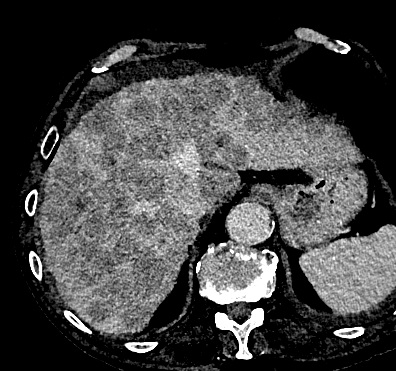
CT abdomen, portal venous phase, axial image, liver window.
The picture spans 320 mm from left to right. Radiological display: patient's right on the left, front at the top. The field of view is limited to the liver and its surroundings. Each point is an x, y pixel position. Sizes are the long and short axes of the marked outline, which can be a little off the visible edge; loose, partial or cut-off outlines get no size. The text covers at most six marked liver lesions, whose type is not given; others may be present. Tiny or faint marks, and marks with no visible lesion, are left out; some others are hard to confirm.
On this image: One marked liver lesion appears as at least seven separate parts on this slice. (1a) Large faintly hypoattenuating part, mostly in the right hepatic lobe, at (120, 272). (1b) Large hypoattenuating part, in the liver, at (200, 98). (1c) Lobulated hypoattenuating part in the left hepatic lobe, at (261, 110). (1d) 30 x 19 mm oval hypoattenuating part in the liver, at (214, 186). (1e) Mildly hypoattenuating part in the left hepatic lobe, at (245, 86). (1f) Faintly hypoattenuating part in the right lobe, at (71, 157). Part 1a is hypoattenuating to the liver parenchyma by about 15 HU (70 versus 85 HU). It may consist of adjoining lesions.